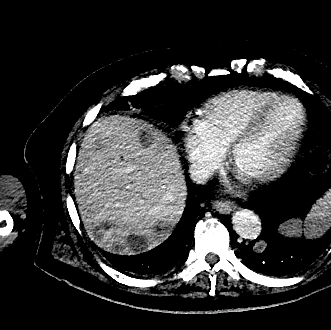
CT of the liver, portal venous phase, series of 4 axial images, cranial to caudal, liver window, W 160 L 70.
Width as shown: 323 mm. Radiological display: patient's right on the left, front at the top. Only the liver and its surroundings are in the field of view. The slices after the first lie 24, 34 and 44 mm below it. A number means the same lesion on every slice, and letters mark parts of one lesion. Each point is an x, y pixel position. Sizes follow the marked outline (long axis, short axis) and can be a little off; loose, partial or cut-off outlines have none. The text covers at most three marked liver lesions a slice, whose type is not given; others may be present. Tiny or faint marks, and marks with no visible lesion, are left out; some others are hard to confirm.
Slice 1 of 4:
There are at least four marked areas on this slice; they are parts of at least two liver lesions. (1a) 41 by 20 mm poorly enhancing, hypoattenuating part in the right liver lobe, posteriorly, at (134, 243). (1b) 24 by 14 mm hypoattenuating, poorly enhancing part in the right liver lobe, posteriorly, at (98, 232). (1c) 18 by 14 mm poorly enhancing, hypoattenuating part in the right hepatic lobe, posteriorly, at (160, 230). Part 1a measures about 40 HU against about 75 HU in the liver around it.
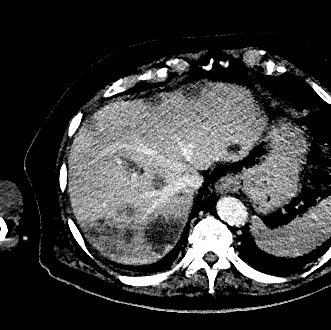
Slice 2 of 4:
This slice shows seven marked areas, which belong to six liver lesions. (1a) Hypoattenuating, poorly enhancing part mainly in the right lobe, 96 by 39 mm overall, at (160, 231). (2) Poorly enhancing, hypoattenuating lesion in the left hepatic lobe, abutting the liver capsule, at (195, 90). It is larger on the slices below. (3) 15 by 14 mm poorly enhancing, hypoattenuating focal lesion in the right hepatic lobe, at (158, 182). Part 1a is hypoattenuating to the liver parenchyma by about 45 HU (35 versus 80 HU). Its outline is notched, as when neighboring lesions touch.
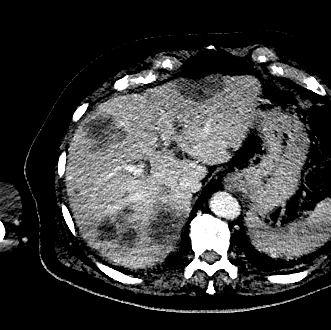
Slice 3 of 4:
This slice shows seven marked areas, which belong to six liver lesions. (2) Hypoattenuating lesion in the left lobe, at (201, 86). (1a) 44 by 38 mm rounded hypoattenuating, poorly enhancing part mainly in the right lobe, at (164, 227). (1b) Lobulated hypoattenuating, poorly enhancing part in the right lobe, toward the back, 45 by 39 mm overall, at (116, 229).
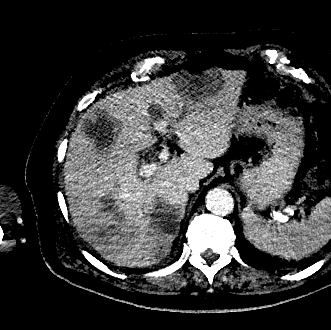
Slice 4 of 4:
This slice shows five marked areas, which belong to four liver lesions. (2) Hypoattenuating mass lesion in the left lobe, at (198, 84). (4) 46 by 39 mm hypoattenuating lesion in the right lobe, at (103, 130). (1a) Poorly enhancing, hypoattenuating part, 43 by 34 mm, mostly in the right hepatic lobe, at (164, 218). Lesion 2's attenuation is about 30 HU; the adjacent liver is about 70 HU. Its attenuation is heterogeneous.
IMPRESSION: More than 15 liver lesions are marked in the scan in both lobes. The largest is 10.3 x 6.3 x 9.4 cm in extent (transverse x anteroposterior x craniocaudal), about 140 mL.